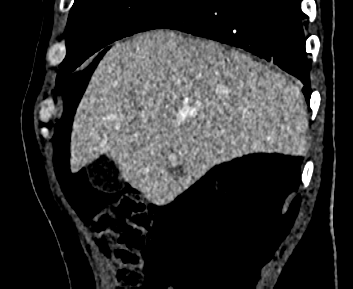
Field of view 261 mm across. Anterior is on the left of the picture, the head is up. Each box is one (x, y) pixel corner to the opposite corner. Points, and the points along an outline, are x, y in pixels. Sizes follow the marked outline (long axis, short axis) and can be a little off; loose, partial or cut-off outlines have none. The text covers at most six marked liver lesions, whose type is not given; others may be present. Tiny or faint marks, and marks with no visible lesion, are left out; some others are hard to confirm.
CT abdomen, portal venous phase, sagittal reformatted image, liver window.
{"findings": "A hypoattenuating lesion is seen in the right liver lobe; it measures about 15 x 13 mm on this plane.", "appearance": "It is hypoattenuating to the liver parenchyma by about 30 HU (75 versus 105 HU).", "position": "170,164 183,165 184,176 179,181 176,181 168,174 167,167.", "impression": "Hypoattenuating lesion, 1.5 cm, in the right liver lobe."}